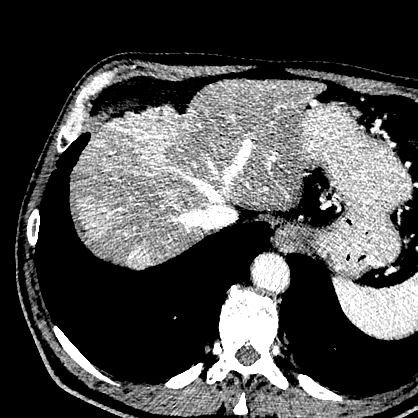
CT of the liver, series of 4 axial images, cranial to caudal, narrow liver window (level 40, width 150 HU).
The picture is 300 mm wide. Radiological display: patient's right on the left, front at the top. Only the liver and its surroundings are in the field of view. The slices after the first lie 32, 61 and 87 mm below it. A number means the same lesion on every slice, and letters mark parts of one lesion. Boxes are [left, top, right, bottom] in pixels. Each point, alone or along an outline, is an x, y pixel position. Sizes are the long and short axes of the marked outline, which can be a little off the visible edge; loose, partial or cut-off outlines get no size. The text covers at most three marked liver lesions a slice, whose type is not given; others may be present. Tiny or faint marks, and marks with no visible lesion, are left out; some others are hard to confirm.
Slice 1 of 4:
(1) This slice shows a hyperattenuating lesion in the right lobe, abutting the liver capsule, about 14 by 14 mm. It measures about 85 HU against about 55 HU in the liver around it. Position: [131, 250, 149, 268].
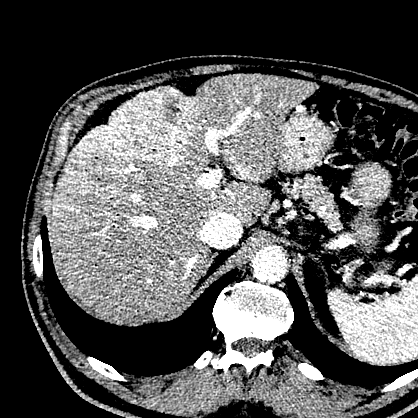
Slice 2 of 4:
(2) Focal lesion in the liver, subcapsular. Its attenuation is heterogeneous, from about 25 to 105 HU. Location on the image: (168, 101).
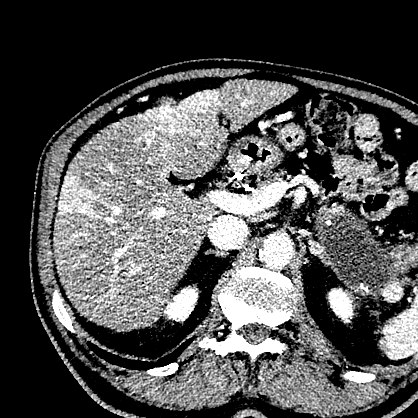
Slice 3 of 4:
(2) Hypoattenuating lesion in the liver. This slice passes near its lower end. It measures about 55 HU against about 85 HU in the liver around it. Location on the image: (164, 103).
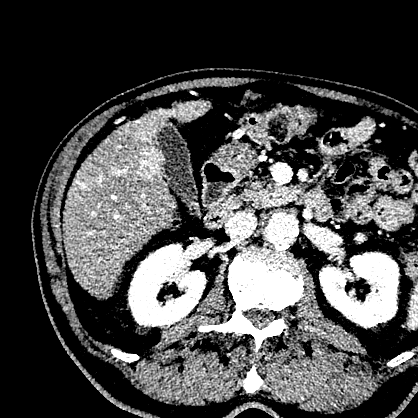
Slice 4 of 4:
(3) A hyperattenuating focal lesion is seen in the right lobe. It measures about 90 HU against about 60 HU in the liver around it. It lies at (148, 165).
Impression: Three marked liver lesions are seen on these slices.